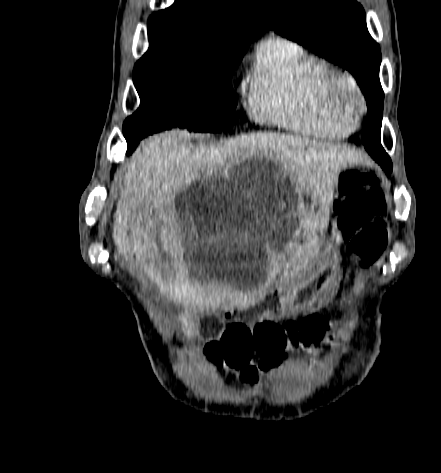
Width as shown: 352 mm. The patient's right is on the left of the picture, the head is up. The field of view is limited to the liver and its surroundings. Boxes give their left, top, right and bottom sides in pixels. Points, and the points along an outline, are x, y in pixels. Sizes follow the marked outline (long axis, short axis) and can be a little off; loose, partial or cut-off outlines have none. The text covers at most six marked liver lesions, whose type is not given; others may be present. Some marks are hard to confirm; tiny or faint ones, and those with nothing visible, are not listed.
Portal venous CT of the liver, coronal reformatted image, narrow liver window (level 70, width 180 HU).
- Findings: One marked liver lesion appears as at least two separate parts on this plane. (1a) Large hypoattenuating, poorly enhancing part mostly in the left hepatic lobe, at (230, 219). (1b) Large slightly hypoattenuating part, mostly in the right hepatic lobe, at (141, 225).
- Appearance: Part 1a measures about 40 HU against about 90 HU in the liver around it.